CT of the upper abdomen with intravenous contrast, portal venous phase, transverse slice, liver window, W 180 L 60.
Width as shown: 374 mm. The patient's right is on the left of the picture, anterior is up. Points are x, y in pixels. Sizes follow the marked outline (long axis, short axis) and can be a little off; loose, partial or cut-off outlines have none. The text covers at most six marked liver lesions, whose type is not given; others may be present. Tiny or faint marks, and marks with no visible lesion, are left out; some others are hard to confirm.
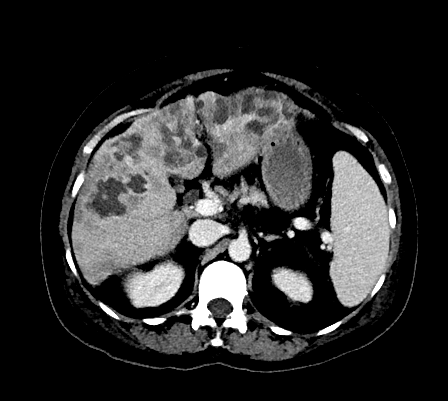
- Findings: There are at least four marked areas on this slice; they are parts of at least two liver lesions. (1a) Large hypoattenuating part mainly in the left lobe, abutting the liver capsule, at (177, 128). (2) 5.6 x 3.7 cm ovoid hypoattenuating lesion mostly in the right hepatic lobe, at (106, 196). (1b) 3.2 x 2.2 cm hypoattenuating, poorly enhancing part in the liver, at (130, 145). (1c) Poorly enhancing, hypoattenuating part, in the left liver lobe, subcapsular, at (219, 149).
- Appearance: Part 1a is hypoattenuating to the liver parenchyma by about 35 HU (45 versus 80 HU). It enhances only in part, measuring from about 15 to 80 HU. Its outline is notched, as when neighboring lesions touch.
- Impression: Multiple liver lesions in both lobes. All are hypoattenuating to the liver.